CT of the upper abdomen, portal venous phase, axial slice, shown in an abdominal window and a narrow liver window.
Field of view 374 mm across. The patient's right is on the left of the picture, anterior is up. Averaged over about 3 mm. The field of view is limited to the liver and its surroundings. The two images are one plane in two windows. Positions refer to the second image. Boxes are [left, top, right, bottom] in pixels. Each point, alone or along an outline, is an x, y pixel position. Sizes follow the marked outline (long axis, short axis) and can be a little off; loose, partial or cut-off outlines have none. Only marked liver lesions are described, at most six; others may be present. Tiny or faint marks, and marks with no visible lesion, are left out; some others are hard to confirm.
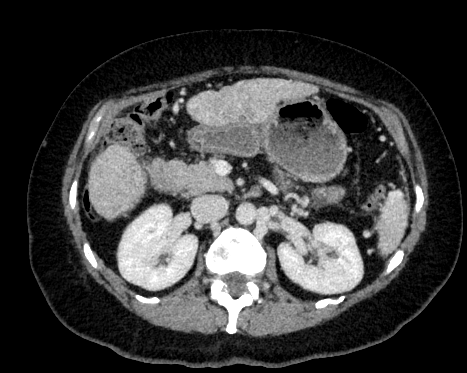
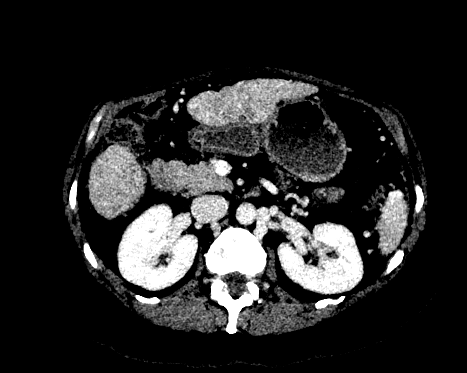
{"findings": "This slice shows a hypoattenuating lesion in the left hepatic lobe.", "appearance": "Its attenuation is about 90 HU; the adjacent liver is about 110 HU.", "position": "It lies at (247, 113).", "impression": "Hypoattenuating lesion in the left hepatic lobe."}